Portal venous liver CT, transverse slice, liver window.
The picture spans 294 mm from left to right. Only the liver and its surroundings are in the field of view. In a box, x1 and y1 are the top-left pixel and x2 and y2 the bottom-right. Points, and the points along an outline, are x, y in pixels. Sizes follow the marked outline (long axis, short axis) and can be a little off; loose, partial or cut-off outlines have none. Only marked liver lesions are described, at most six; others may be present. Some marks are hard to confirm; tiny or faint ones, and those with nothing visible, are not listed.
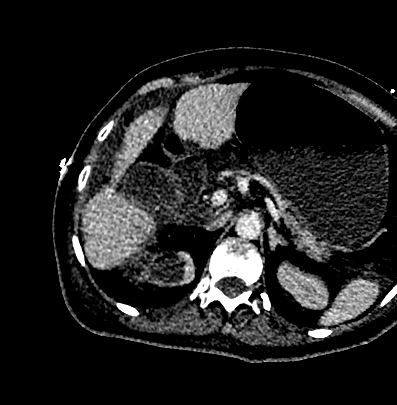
{"findings": "There is a hypoattenuating focal lesion in the liver.", "position": "It lies at (190, 144).", "impression": "Hypoattenuating focal lesion in the liver."}